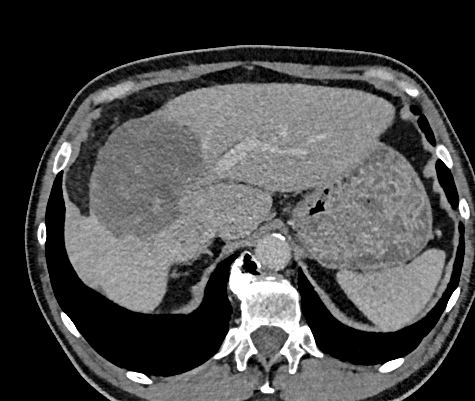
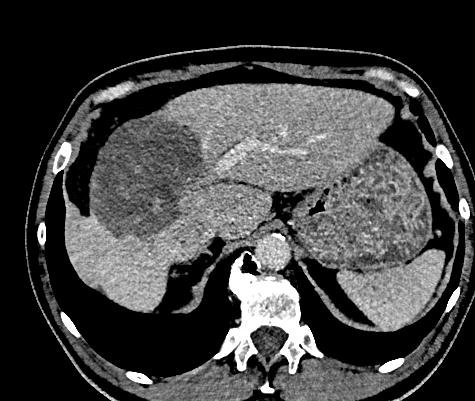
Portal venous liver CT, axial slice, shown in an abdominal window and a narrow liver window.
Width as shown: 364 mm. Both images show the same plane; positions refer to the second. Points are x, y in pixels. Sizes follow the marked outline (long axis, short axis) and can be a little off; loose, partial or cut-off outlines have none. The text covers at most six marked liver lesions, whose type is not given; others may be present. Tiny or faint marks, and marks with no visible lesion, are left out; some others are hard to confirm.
Findings: There is an ovoid hypoattenuating, poorly enhancing lesion mostly in the right hepatic lobe, abutting the liver capsule, measuring about 101 x 74 mm. It is hypoattenuating to the liver parenchyma by about 45 HU (40 versus 85 HU).
Conclusion: Ovoid hypoattenuating, poorly enhancing lesion mostly in the right hepatic lobe, up to 10.1 cm here.